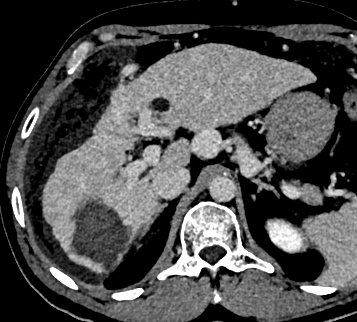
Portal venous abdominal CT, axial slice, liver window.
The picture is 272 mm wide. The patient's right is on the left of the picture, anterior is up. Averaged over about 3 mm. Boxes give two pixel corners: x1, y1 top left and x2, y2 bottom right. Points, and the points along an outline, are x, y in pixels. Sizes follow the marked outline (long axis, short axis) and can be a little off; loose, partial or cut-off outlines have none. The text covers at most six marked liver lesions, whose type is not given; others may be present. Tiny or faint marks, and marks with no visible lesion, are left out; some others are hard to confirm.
This slice shows two marked liver lesions. (1) Round poorly enhancing, hypoattenuating mass, 46 x 42 mm, in the right lobe, toward the back, outline 89,203 98,203 102,205 106,210 112,212 119,218 125,226 126,243 124,247 114,257 110,259 82,255 74,248 72,244 71,228 74,215 83,205. (2) Hypoattenuating focal lesion, 14 x 11 mm, in the liver, outline 156,98 166,99 168,101 168,108 163,111 154,110 151,107 151,102. Lesion 1 is hypoattenuating to the liver parenchyma by about 70 HU (40 versus 110 HU).